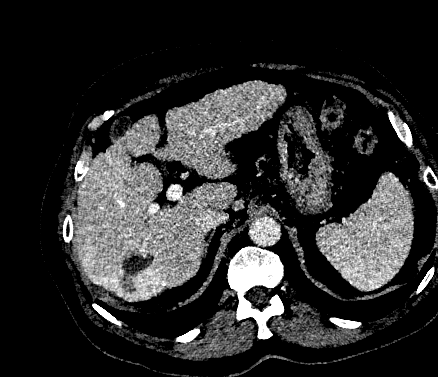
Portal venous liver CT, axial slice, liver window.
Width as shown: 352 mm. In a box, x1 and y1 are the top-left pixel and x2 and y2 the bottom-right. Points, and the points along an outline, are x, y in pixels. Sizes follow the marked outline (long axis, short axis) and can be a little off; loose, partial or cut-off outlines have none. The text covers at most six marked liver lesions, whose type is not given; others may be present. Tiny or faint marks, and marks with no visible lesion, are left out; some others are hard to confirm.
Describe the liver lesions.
There is a hypoattenuating lesion in the right hepatic lobe, posteriorly, measuring about 32 x 17 mm overall.
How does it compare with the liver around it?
It is hypoattenuating to the liver parenchyma by about 90 HU (30 versus 120 HU). It enhances only in part, measuring from about 5 to 85 HU. It could be a cluster of lesions or two adjacent lesions that have merged. It is well circumscribed.
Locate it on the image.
Location on the image: x1=122 y1=254 x2=149 y2=291.